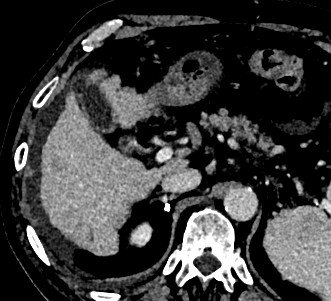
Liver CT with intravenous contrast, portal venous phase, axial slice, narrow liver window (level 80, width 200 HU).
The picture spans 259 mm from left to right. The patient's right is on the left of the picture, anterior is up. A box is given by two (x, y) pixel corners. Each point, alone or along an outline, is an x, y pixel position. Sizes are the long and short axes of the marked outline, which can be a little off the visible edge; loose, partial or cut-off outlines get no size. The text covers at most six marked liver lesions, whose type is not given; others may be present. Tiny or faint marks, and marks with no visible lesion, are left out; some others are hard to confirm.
On this image: Two focal liver lesions are marked on this slice. (1) 13 by 10 mm hypoattenuating lesion in the right liver lobe, outline (55, 155) (58, 156) (62, 161) (63, 167) (60, 170) (54, 170) (50, 165) (51, 159). (2) Hypoattenuating focal lesion, in the right lobe, toward the back, at (91, 238). Lesion 1 measures about 80 HU against about 100 HU in the liver around it.
Impression: Multiple liver lesions in the right lobe, up to 1.3 cm here.